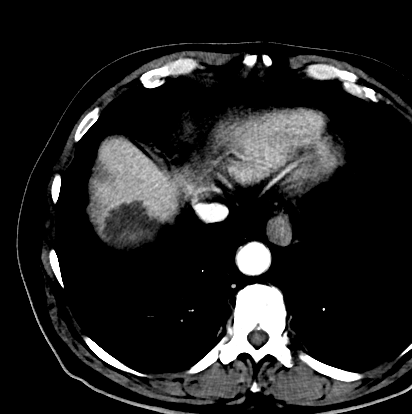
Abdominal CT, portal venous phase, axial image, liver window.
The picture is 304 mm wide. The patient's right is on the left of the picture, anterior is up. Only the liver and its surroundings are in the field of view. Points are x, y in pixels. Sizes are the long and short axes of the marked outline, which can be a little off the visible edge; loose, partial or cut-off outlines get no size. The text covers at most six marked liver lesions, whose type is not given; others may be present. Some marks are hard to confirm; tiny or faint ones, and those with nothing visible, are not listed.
- Findings: This slice shows a hypoattenuating mass in the right hepatic lobe, abutting the liver capsule, about 39 x 32 mm.
- Appearance: Its attenuation is about 30 HU; the adjacent liver is about 90 HU.
- Impression: Hypoattenuating mass, 3.9 cm, in the right hepatic lobe.